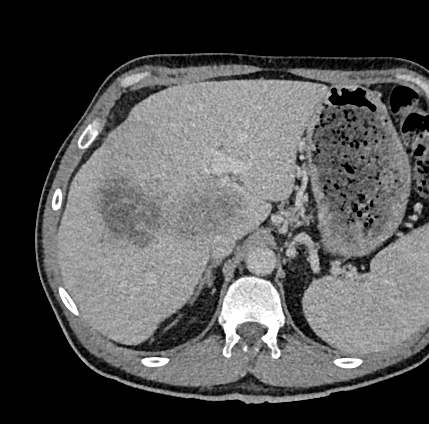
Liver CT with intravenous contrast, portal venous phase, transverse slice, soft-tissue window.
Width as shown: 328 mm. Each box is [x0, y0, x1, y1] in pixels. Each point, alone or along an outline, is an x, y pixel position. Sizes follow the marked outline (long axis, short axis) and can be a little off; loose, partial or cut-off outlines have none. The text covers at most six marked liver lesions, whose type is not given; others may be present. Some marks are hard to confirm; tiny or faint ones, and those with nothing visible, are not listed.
FINDINGS: A lobulated hypoattenuating lesion is seen in the liver; it measures about 116 x 51 mm overall on this slice. Its attenuation is about 55 HU; the adjacent liver is about 90 HU. It is partially enhancing, ranging from about 20 to 85 HU. Its outline is notched, as when neighboring lesions touch. Its edge follows 114,174 130,177 150,194 163,194 168,202 175,202 202,180 210,179 217,186 235,190 243,197 244,220 228,232 203,242 181,239 168,230 159,230 144,247 120,243 108,236 96,205 98,189.
Summary: Lobulated hypoattenuating lesion in the liver, 11.6 cm on this slice.